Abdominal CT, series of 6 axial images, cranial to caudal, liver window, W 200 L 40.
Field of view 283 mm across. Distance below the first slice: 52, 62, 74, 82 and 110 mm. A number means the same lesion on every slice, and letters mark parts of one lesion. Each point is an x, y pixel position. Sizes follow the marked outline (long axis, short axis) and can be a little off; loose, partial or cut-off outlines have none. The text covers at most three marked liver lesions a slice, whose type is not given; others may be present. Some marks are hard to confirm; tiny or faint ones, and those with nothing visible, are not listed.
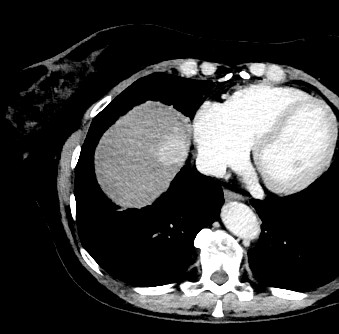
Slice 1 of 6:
(1) There is a hyperattenuating focal lesion in the liver. It measures about 90 HU against about 60 HU in the liver around it. It lies at (172, 152).
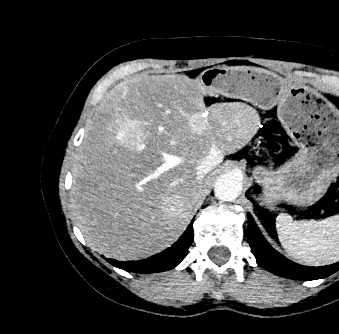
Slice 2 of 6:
Two focal liver lesions are marked on this slice. (2) Rounded hyperattenuating focal lesion, mainly in the right lobe, at (130, 133). It is larger on the slices below. (3) 16 by 15 mm rounded hyperattenuating focal lesion in the left lobe, at (197, 122). Lesion 2's attenuation is about 100 HU; the adjacent liver is about 65 HU.
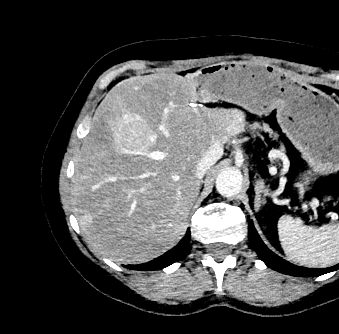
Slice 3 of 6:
Two marked liver lesions are seen on this slice. (2) Round hyperattenuating lesion, 35 by 30 mm, mainly in the right lobe, at (132, 133). (4) 8 mm hyperattenuating focal lesion in the right hepatic lobe, at (86, 219). At this size, lesion 4 is too small to characterize. Lesion 2 is hyperattenuating to the liver parenchyma by about 30 HU (95 versus 65 HU).
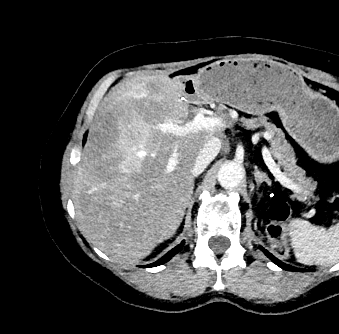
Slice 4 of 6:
One marked liver lesion appears as two separate parts on this slice. (2a) Mildly hypoattenuating part, in the right lobe, at (101, 139). (2b) Part mainly in the right lobe, at (132, 134). Part 2a measures about 55 HU against about 70 HU in the liver around it. It may consist of adjoining lesions.
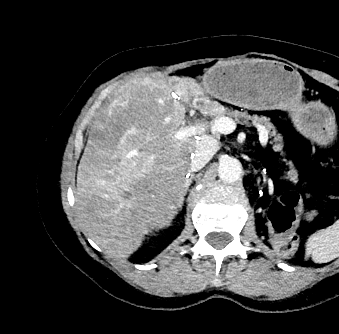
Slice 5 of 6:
At least two marked liver lesions are seen on this slice. (2) Lesion in the right hepatic lobe, at (107, 129). (5) Hypoattenuating lesion, 7 mm, in the right hepatic lobe, at (126, 195). Lesion 5 is too small to characterize.
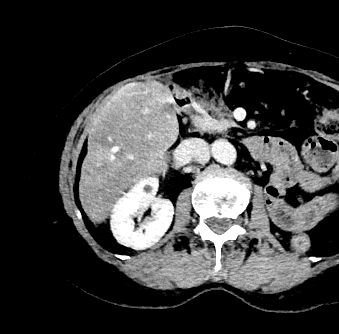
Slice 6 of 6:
(2) Hypoattenuating lesion in the right hepatic lobe. This slice passes near its lower end. It measures about 50 HU against about 70 HU in the liver around it. Position: (101, 139).
Conclusion: These slices show five marked liver lesions in both lobes.